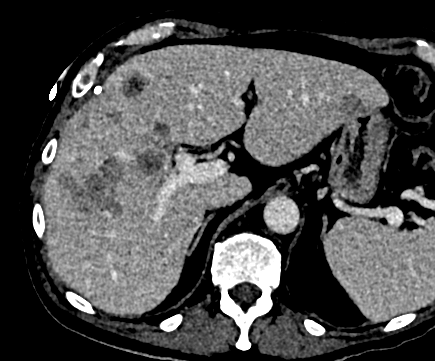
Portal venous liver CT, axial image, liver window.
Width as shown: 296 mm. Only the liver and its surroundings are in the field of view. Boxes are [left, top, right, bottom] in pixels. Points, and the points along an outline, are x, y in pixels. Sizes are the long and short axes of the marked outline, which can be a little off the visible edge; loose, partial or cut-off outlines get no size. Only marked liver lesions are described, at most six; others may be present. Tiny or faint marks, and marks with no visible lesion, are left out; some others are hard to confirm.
At least four marked liver lesions are seen on this slice. (1) Large hypoattenuating mass, mostly in the right hepatic lobe, at (96, 187). (2) Poorly enhancing, hypoattenuating lesion, 1.8 x 1.4 cm, in the liver, within [122, 73, 146, 96]. (3) Hypoattenuating lesion, 1.4 x 1.2 cm, in the left hepatic lobe, within [341, 94, 361, 111]. (4) 0.8 cm hypoattenuating lesion in the right liver lobe, toward the front, within [108, 111, 119, 121]. Lesion 1 measures about 85 HU against about 110 HU in the liver around it. It shows heterogeneous contrast enhancement, from about 55 to 110 HU. It may consist of adjoining lesions.